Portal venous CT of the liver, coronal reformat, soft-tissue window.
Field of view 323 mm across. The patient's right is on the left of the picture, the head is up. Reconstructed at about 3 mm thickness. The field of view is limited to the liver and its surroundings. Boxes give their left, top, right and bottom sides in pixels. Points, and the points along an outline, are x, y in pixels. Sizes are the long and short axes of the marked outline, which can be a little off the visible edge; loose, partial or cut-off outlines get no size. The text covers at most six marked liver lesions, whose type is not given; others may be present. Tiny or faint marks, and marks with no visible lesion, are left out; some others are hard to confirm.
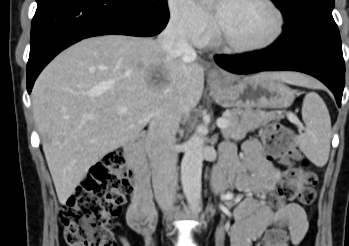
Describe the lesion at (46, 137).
Hypoattenuating lesion in the right lobe, about 0.9 cm. At this size it is too small to characterize.
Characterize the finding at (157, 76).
Round hypoattenuating lesion in the liver, about 3.0 x 2.5 cm. It is hypoattenuating to the liver parenchyma by about 35 HU (75 versus 110 HU).